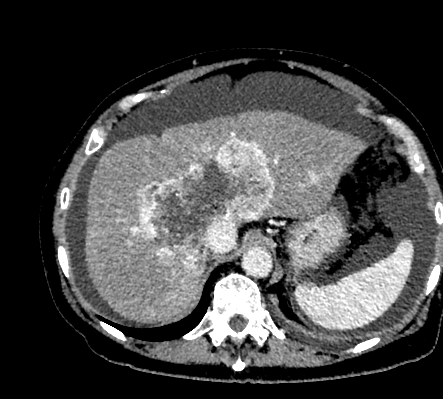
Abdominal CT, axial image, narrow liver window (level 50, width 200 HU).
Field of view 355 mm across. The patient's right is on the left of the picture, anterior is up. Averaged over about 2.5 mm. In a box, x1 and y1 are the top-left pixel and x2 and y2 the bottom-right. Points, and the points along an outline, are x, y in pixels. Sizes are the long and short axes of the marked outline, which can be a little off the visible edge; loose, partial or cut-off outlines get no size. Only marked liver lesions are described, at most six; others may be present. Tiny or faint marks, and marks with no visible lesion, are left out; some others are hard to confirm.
There is a large hypoattenuating lesion in the liver. It measures about 50 HU against about 85 HU in the liver around it. Its attenuation is heterogeneous, from about 15 to 100 HU. It may consist of adjoining lesions. Position: (182, 214).